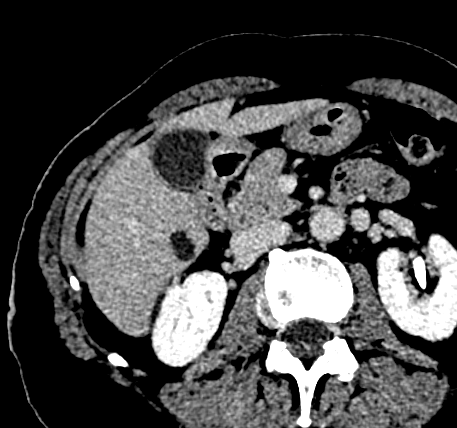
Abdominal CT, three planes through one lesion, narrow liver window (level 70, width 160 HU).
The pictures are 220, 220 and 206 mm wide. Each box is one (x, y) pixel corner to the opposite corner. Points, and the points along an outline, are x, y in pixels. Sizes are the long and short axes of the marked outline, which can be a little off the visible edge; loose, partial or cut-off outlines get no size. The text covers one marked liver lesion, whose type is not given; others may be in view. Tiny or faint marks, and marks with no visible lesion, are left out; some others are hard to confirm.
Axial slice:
There is an oval hypoattenuating focal lesion in the right liver lobe, measuring about 1.4 x 1.1 cm. It measures about 5 HU against about 85 HU in the liver around it. It is well circumscribed. Position: (170, 231) to (194, 258).
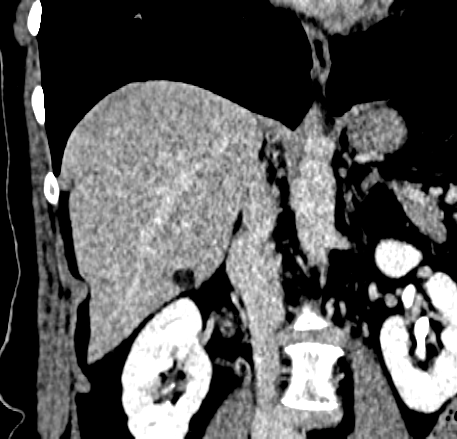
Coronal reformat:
1.2 x 1.0 cm. Its bounding box is (171, 268) to (194, 288).
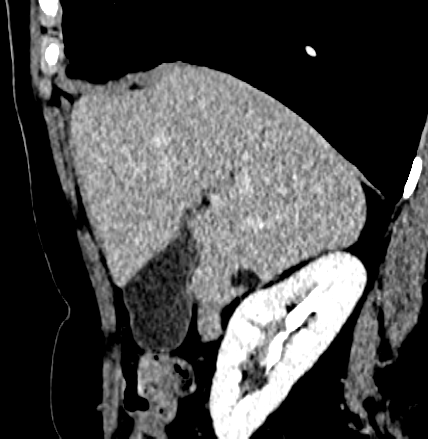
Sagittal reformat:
1.4 x 1.0 cm. It lies within (231, 268) to (258, 288).
IMPRESSION: The lesion spans 12 mm transverse, 13 mm anteroposterior and 10 mm craniocaudal, volume about 0.88 mL.